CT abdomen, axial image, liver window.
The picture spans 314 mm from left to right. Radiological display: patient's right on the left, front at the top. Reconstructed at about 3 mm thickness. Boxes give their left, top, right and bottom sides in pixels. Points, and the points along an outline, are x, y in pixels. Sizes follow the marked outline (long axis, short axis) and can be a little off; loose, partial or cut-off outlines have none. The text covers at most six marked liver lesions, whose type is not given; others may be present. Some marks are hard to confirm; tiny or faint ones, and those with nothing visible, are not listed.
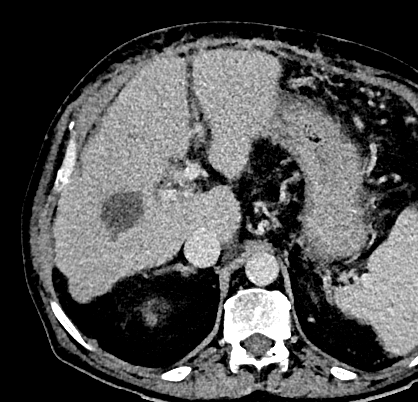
Findings: Hypoattenuating lesion in the right liver lobe, about 37 x 30 mm. It measures about 15 HU against about 65 HU in the liver around it. Outline: (126, 192) (138, 192) (140, 194) (143, 213) (134, 225) (114, 234) (101, 220) (101, 207) (103, 202) (111, 196).
Summary: Hypoattenuating lesion in the right liver lobe, up to 3.7 cm here.